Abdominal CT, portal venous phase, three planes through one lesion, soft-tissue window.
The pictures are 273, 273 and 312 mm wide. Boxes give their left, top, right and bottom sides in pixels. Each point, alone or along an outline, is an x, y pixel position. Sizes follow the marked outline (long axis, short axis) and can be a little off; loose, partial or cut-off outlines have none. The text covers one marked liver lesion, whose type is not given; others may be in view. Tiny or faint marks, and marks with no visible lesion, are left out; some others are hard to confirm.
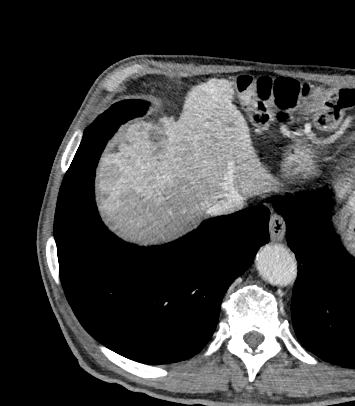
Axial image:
There is a lesion in the right liver lobe, measuring about 15 by 14 mm. Position: left=101, top=165, right=120, bottom=182.
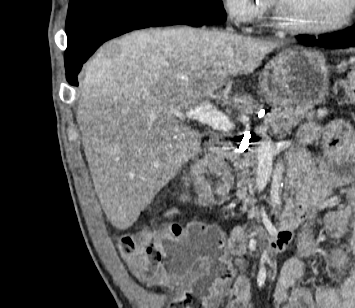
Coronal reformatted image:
16 by 13 mm. Its bounding box is left=101, top=42, right=120, bottom=59.
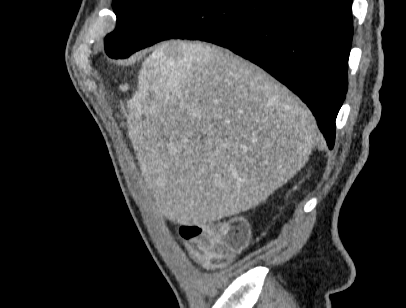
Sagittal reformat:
15 by 13 mm. Its bounding box is left=165, top=42, right=182, bottom=59.
IMPRESSION: The lesion spans 15 mm transverse, 14 mm anteroposterior and 14 mm craniocaudal, volume about 1.5 mL.